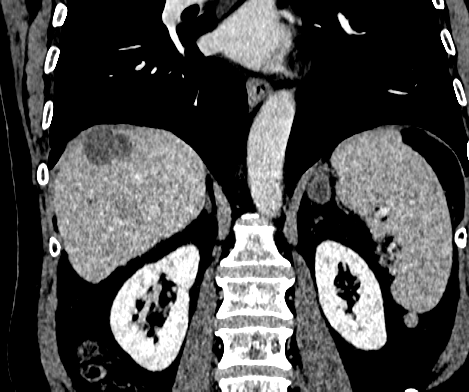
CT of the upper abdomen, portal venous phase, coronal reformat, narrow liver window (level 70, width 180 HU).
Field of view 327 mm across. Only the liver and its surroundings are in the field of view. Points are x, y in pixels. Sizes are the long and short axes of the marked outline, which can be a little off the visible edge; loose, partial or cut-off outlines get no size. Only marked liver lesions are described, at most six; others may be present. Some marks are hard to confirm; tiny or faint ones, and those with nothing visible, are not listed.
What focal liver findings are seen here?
This plane shows two marked liver lesions. (1) Hypoattenuating, poorly enhancing mass lesion, 36 by 27 mm, in the right lobe, subcapsular, at (101, 146). (2) Faintly hypoattenuating lesion, in the right hepatic lobe, at (126, 209).
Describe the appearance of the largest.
Lesion 1 measures about 45 HU against about 85 HU in the liver around it.